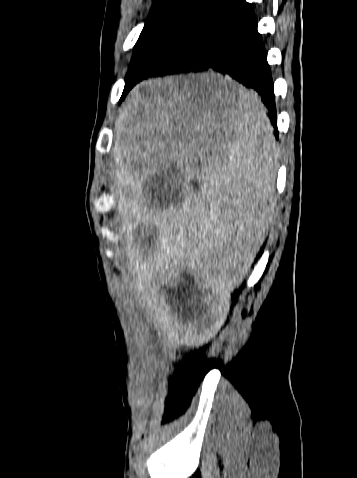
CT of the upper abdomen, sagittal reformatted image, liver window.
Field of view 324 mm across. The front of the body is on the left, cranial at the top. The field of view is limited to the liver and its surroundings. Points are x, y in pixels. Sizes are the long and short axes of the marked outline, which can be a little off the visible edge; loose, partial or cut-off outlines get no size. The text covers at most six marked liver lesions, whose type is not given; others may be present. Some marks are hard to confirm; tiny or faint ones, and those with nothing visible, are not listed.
- Findings: There are at least four marked areas on this plane; they are parts of at least three liver lesions. (1a) Large hypoattenuating part, in the right hepatic lobe, at (204, 116). (2) Hypoattenuating mass, 52 x 41 mm, in the right lobe, at (187, 301). (3) 34 x 23 mm oval hypoattenuating lesion in the right liver lobe, at (146, 237). (1b) Hypoattenuating part, in the right hepatic lobe, abutting the liver capsule, at (160, 80).
- Appearance: Part 1a's attenuation is about 55 HU; the adjacent liver is about 75 HU. It could be a cluster of lesions or two adjacent lesions that have merged.
- Impression: Multiple liver lesions in the right lobe. All are hypoattenuating to the liver.